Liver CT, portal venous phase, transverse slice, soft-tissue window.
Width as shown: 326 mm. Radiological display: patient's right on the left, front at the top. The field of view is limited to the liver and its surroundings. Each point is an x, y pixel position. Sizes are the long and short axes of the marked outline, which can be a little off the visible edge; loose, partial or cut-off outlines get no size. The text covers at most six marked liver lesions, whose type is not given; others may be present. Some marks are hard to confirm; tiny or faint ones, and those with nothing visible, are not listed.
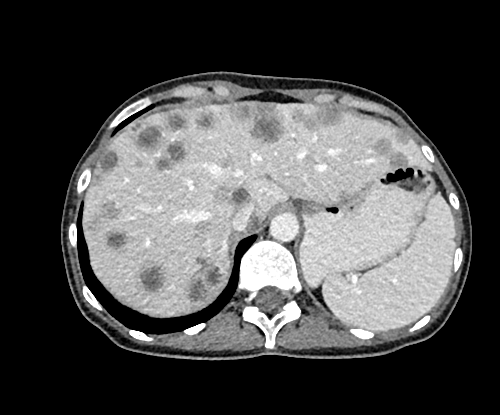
{"findings": "This slice shows 12 marked areas, which belong to ten liver lesions. (1) Hypoattenuating lesion, in the liver, at (168, 142). (2a) Ovoid hypoattenuating part in the left hepatic lobe, subcapsular, at (268, 124). This slice passes near its upper end. (3) Ovoid hypoattenuating focal lesion, 2.9 x 2.0 cm, mostly in the right hepatic lobe, at (208, 277). (2b) Lobulated hypoattenuating part in the left lobe, at (327, 115). This slice passes near its upper end. (4) Lobulated hypoattenuating lesion in the left lobe, subcapsular, 2.7 x 1.2 cm overall, at (383, 147). (5) 1.9 x 1.7 cm poorly enhancing, hypoattenuating focal lesion in the right hepatic lobe, toward the back, at (152, 277).", "appearance": "Lesion 1 measures about 65 HU against about 135 HU in the liver around it. It is partially enhancing, ranging from about 30 to 145 HU. It could be a cluster of lesions or two adjacent lesions that have merged. It is well circumscribed.", "impression": "Multiple liver lesions in both lobes. All are hypoattenuating to the liver."}